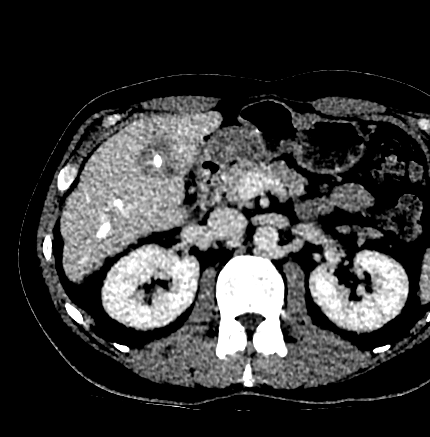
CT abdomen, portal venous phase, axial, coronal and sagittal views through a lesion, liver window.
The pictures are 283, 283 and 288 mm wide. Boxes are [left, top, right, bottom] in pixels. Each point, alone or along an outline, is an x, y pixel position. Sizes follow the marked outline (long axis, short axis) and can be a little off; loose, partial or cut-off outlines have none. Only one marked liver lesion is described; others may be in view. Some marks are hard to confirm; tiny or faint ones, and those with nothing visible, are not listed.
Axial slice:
There is a round heterogeneous mass in the liver, measuring about 30 x 28 mm. Its edge follows 155,136 165,137 170,142 171,150 179,168 178,174 171,178 145,174 137,163 138,152 151,138.
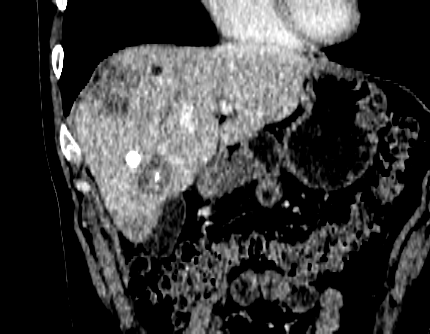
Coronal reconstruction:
34 x 27 mm overall. Outline: 128,155 138,155 140,164 143,164 144,161 149,161 153,155 161,155 162,158 166,158 172,167 173,178 164,193 141,193 141,191 138,190 136,176 139,167 130,166 127,160.
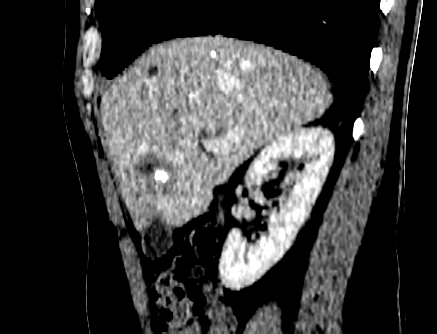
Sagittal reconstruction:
It lies at (157, 176).
IMPRESSION: Round heterogeneous mass in the liver.